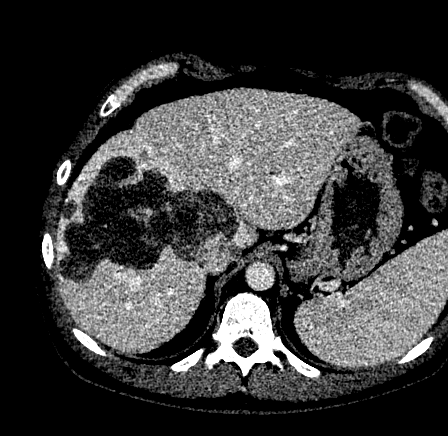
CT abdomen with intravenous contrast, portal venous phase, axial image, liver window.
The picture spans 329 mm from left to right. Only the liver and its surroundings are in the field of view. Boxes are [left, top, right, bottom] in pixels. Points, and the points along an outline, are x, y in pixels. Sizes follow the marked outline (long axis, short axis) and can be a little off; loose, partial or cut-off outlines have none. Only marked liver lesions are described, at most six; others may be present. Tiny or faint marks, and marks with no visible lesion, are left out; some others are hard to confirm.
FINDINGS: This slice shows a lobulated hypoattenuating mass mostly in the right hepatic lobe, about 136 x 85 mm overall. Its attenuation is about 40 HU; the adjacent liver is about 115 HU. It enhances only in part. It may consist of adjoining lesions. It is well defined. It lies within [60, 157, 239, 281].
Summary: Lobulated hypoattenuating mass, 13.6 cm, mostly in the right hepatic lobe.